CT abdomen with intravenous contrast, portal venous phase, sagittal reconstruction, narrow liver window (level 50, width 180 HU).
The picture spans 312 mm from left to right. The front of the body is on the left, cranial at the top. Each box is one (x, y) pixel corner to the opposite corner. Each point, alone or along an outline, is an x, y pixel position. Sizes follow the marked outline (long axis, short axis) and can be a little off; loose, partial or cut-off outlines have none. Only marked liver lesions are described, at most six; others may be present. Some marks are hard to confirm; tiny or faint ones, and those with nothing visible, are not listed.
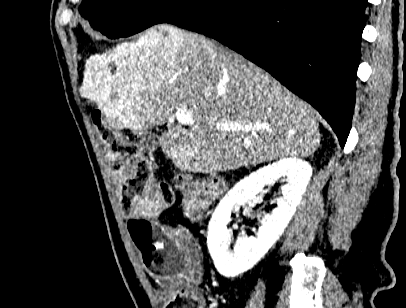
FINDINGS: This plane shows at least two marked liver lesions. (1) Hypoattenuating lesion, 8 by 5 mm, in the liver, within (110, 64) to (115, 73). (2) 6 mm hypoattenuating lesion in the liver, within (162, 31) to (168, 37). At this size, lesion 1 is too small to characterize.
Conclusion: Multiple liver lesions, up to 8 mm here.